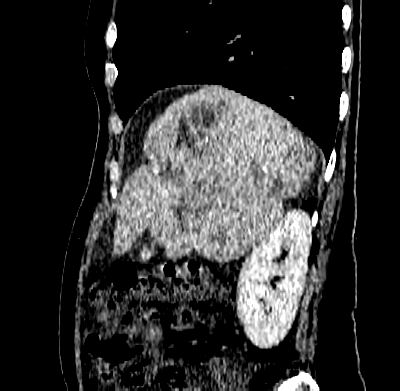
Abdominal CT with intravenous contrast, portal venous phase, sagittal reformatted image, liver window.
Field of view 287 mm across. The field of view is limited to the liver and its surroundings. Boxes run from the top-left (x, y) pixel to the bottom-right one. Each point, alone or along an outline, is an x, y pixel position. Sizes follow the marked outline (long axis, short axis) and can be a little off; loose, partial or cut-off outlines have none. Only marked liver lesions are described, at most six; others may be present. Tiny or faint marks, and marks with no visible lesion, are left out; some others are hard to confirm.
FINDINGS: There are three marked areas on this plane; they are parts of two liver lesions. (1a) Large lobulated mildly hypoattenuating part mostly in the right hepatic lobe, at (192, 127). (1b) Slightly hypoattenuating part in the right liver lobe, at (202, 201). (2) Hypoattenuating focal lesion, 8 mm, in the right lobe, within (274, 181) to (283, 191). Part 1a measures about 75 HU against about 90 HU in the liver around it. It enhances only in part, measuring from about 30 to 100 HU. It could be a cluster of lesions or two adjacent lesions that have merged.
Summary: Multiple liver lesions in the right lobe. All are hypoattenuating to the liver.